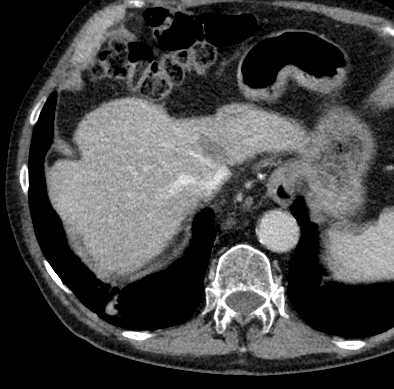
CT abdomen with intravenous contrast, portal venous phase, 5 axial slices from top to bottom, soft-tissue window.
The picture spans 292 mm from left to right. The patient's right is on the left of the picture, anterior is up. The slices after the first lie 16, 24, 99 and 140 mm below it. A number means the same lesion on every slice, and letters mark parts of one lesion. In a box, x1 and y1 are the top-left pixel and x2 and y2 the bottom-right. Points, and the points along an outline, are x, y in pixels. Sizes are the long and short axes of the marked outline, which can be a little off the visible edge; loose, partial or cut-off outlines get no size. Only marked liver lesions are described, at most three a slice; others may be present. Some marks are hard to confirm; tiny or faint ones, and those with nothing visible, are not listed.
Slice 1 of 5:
(1) Hypoattenuating lesion mostly in the left hepatic lobe. Its attenuation is about 65 HU; the adjacent liver is about 105 HU. It shows heterogeneous contrast enhancement, from about 40 to 100 HU. Position: (217, 146).
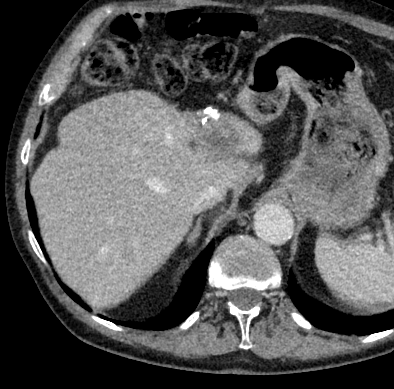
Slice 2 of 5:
(1) Hypoattenuating mass lesion mostly in the left hepatic lobe, about 40 x 31 mm. It measures about 55 HU against about 105 HU in the liver around it. It is partially enhancing, ranging from about 20 to 85 HU. It lies within x1=189 y1=119 x2=242 y2=161.
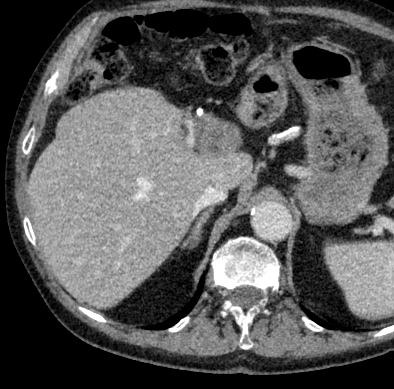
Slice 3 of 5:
(1) Round hypoattenuating, poorly enhancing lesion mostly in the left hepatic lobe, subcapsular, about 31 x 26 mm. Its attenuation is about 55 HU; the adjacent liver is about 100 HU. Its bounding box is x1=197 y1=122 x2=238 y2=156.
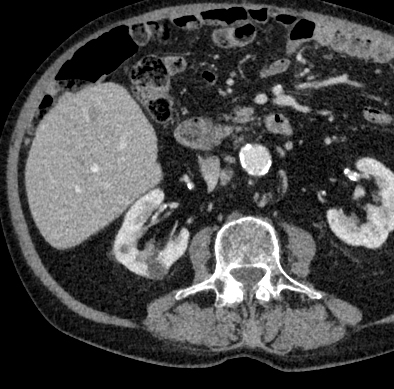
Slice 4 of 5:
(2) Rounded hypoattenuating focal lesion in the right liver lobe, toward the front, about 10 x 8 mm. It measures about 70 HU against about 105 HU in the liver around it. Location on the image: x1=89 y1=108 x2=99 y2=120.
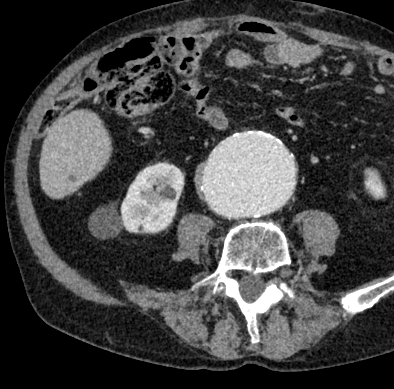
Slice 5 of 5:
(3) There is a hypoattenuating focal lesion in the right hepatic lobe, measuring about 6 mm. At this size it is too small to characterize. Location on the image: x1=69 y1=174 x2=75 y2=181.
Summary: The scan holds three marked liver lesions in both lobes.